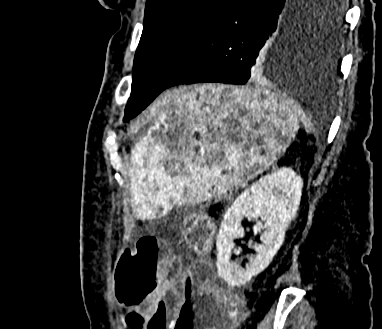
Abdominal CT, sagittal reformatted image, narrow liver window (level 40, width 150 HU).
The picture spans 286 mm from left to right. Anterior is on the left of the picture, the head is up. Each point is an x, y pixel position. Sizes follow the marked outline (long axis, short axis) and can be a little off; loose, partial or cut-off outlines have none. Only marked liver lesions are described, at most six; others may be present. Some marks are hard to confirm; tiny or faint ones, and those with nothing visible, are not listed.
Findings: A large hypoattenuating lesion is seen in the right liver lobe. It measures about 45 HU against about 65 HU in the liver around it. It could be a cluster of lesions or two adjacent lesions that have merged. Location on the image: (228, 130).
Impression: Large hypoattenuating lesion in the right liver lobe on this plane.